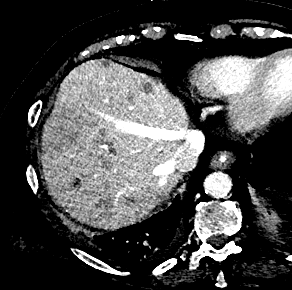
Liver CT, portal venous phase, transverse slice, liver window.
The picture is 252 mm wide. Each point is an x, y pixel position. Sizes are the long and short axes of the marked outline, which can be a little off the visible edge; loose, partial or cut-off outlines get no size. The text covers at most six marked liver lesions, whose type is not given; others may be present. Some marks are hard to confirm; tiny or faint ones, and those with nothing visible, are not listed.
Description: This slice shows at least seven marked liver lesions. (1) 11 x 10 mm round hypoattenuating focal lesion in the liver, at (146, 87). (2) Hypoattenuating focal lesion, in the right hepatic lobe, toward the back, at (105, 204). (3) 9 x 7 mm hypoattenuating lesion in the right hepatic lobe, at (77, 182). (4) 8 mm hypoattenuating lesion in the right liver lobe, toward the back, at (130, 201). (5) 6 mm hypoattenuating focal lesion in the right liver lobe, toward the front, at (105, 63). (6) Hypoattenuating focal lesion, in the right liver lobe, posteriorly, at (161, 197). This slice passes near its upper end. At this size, lesions 3 and 5 are too small to characterize. Lesion 1 is hypoattenuating to the liver parenchyma by about 45 HU (80 versus 125 HU).
Summary: Multiple liver lesions. All are hypoattenuating to the liver.